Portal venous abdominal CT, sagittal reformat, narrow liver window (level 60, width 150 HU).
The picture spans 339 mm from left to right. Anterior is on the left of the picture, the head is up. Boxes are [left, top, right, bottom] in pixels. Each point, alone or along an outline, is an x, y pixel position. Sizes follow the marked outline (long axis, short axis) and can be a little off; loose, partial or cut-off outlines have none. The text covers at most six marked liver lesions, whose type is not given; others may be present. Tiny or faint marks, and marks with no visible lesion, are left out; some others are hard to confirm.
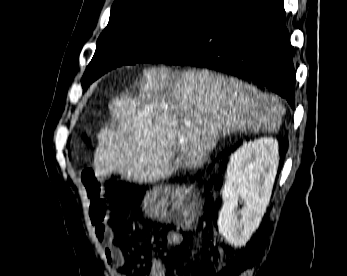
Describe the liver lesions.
This plane shows a hypoattenuating lesion in the right liver lobe.
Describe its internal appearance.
Its attenuation is about 35 HU; the adjacent liver is about 70 HU.
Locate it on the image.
It lies at (134, 92).